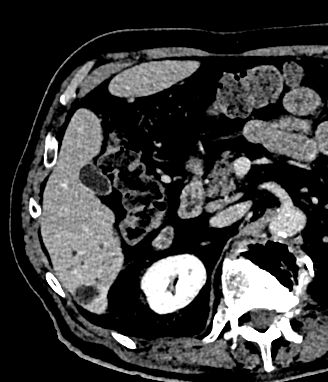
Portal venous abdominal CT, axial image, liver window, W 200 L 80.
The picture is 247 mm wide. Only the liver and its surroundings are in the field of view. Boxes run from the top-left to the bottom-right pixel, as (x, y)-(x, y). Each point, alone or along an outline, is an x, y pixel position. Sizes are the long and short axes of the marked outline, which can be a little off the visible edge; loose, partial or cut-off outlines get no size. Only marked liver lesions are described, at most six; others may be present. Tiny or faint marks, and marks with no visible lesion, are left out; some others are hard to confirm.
On this image: Hypoattenuating lesion in the right liver lobe, posteriorly, about 1.9 x 1.4 cm. It is hypoattenuating to the liver parenchyma by about 90 HU (20 versus 110 HU). Position: (75, 285)-(99, 303).
Impression: Hypoattenuating lesion in the right liver lobe, 1.9 cm on this slice.